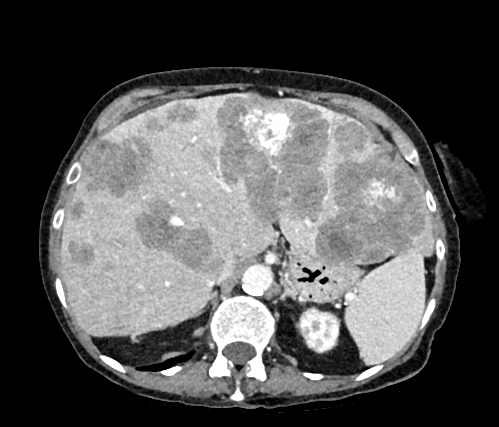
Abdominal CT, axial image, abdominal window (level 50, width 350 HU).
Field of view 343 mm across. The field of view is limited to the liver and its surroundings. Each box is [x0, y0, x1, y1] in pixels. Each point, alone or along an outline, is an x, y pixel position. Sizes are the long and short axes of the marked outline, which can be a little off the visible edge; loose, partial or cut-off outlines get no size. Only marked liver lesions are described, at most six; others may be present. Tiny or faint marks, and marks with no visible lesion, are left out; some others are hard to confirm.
This slice shows seven marked areas, which belong to three liver lesions. (1a) Lobulated heterogeneous part, 161 by 89 mm overall, mostly in the left hepatic lobe, within [218, 95, 420, 264]. (1b) Hypoattenuating part, 52 by 44 mm, mainly in the right lobe, within [84, 138, 152, 196]. (1c) Lobulated hypoattenuating part in the liver, 68 by 32 mm overall, outline 156,199 167,203 174,210 179,222 186,228 203,229 207,233 211,242 211,255 221,263 216,273 213,274 191,268 169,252 149,247 143,243 136,230 135,220 147,204. (2) Hypoattenuating focal lesion, 20 by 16 mm, in the right hepatic lobe, within [69, 242, 93, 265]. (1d) Oval hypoattenuating part, 20 by 13 mm, mostly in the left hepatic lobe, within [168, 103, 196, 121]. (3) Hypoattenuating lesion, 12 by 10 mm, in the right hepatic lobe, within [69, 201, 83, 216]. Part 1a's attenuation is heterogeneous, from about 60 to 190 HU. It could be a cluster of lesions or two adjacent lesions that have merged.